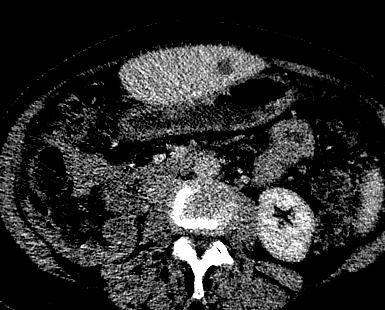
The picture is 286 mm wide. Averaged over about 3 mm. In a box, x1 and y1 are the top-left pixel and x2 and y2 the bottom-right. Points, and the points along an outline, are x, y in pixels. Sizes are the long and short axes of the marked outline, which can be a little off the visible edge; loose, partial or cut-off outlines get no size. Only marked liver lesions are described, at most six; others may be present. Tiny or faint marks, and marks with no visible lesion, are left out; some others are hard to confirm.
CT abdomen, axial slice, liver window.
On this image: There is a rounded hypoattenuating lesion in the liver, measuring about 1.4 x 1.3 cm. Its attenuation is about 45 HU; the adjacent liver is about 90 HU. Position: x1=215 y1=58 x2=232 y2=75.
Impression: Rounded hypoattenuating lesion, 1.4 cm, in the liver.